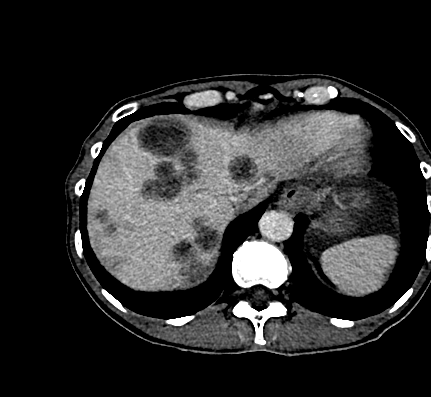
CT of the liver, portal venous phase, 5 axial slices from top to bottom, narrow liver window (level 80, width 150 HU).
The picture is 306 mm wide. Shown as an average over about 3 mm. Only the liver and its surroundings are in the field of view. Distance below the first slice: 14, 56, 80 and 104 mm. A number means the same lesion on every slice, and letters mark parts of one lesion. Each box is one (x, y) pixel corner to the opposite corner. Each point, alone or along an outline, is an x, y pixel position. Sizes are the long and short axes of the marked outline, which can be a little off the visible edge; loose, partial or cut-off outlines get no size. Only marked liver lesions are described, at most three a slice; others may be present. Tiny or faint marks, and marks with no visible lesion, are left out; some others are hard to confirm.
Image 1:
Four focal liver lesions are marked on this slice. (1) Poorly enhancing, hypoattenuating mass lesion in the liver, 61 by 47 mm overall, within (137, 117) to (199, 199). (2) Lobulated hypoattenuating, poorly enhancing mass mostly in the right hepatic lobe, subcapsular, 46 by 27 mm overall, within (172, 219) to (218, 283). (3) 21 by 20 mm round poorly enhancing, hypoattenuating focal lesion in the liver, within (229, 156) to (257, 183). Lesion 1 is hypoattenuating to the liver parenchyma by about 50 HU (45 versus 95 HU). It may consist of adjoining lesions.
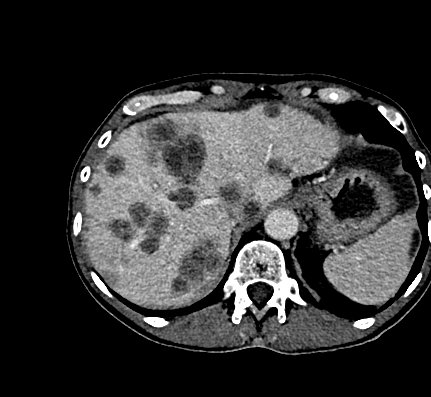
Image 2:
There are eight marked areas on this slice; they are parts of seven liver lesions. (1) Lobulated hypoattenuating, poorly enhancing lesion in the liver, 66 by 42 mm overall, within (145, 119) to (205, 209). (2) 46 by 26 mm poorly enhancing, hypoattenuating lesion mostly in the right hepatic lobe, within (172, 239) to (222, 293). (4a) Hypoattenuating, poorly enhancing part in the right lobe, at (154, 225). This slice passes near its upper end. Lesion 1 measures about 50 HU against about 95 HU in the liver around it. It may consist of adjoining lesions.
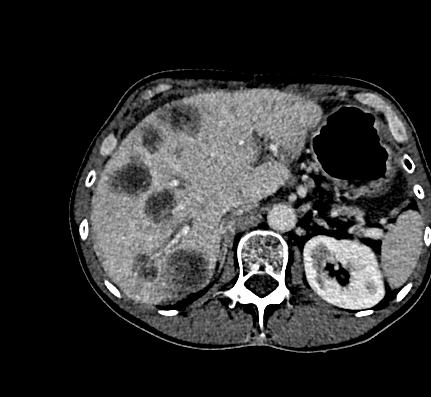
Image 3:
This slice shows three marked areas, which belong to two liver lesions. (2) Lobulated hypoattenuating, poorly enhancing lesion in the right hepatic lobe, toward the back, 55 by 34 mm overall, within (133, 249) to (209, 296). (4a) Hypoattenuating, poorly enhancing part in the right liver lobe, 54 by 30 mm overall, outline 132,156 138,156 148,168 151,176 150,190 152,192 169,189 174,194 176,203 173,210 173,215 172,218 166,223 155,223 148,217 145,212 145,194 130,196 117,192 110,187 109,178 112,173 127,163. (4b) Lobulated hypoattenuating, poorly enhancing part in the liver, 48 by 27 mm overall, within (140, 102) to (201, 151). Lesion 2's attenuation is about 50 HU; the adjacent liver is about 90 HU. It could be a cluster of lesions or two adjacent lesions that have merged.
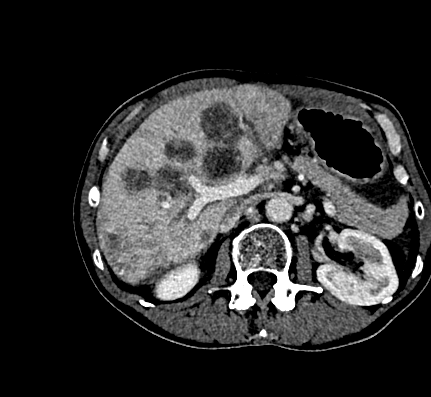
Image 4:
This slice shows at least three marked liver lesions. (4) Poorly enhancing, hypoattenuating lesion in the liver, 95 by 51 mm overall, within (122, 102) to (244, 197). (5) 11 by 10 mm round hypoattenuating lesion in the right liver lobe, within (105, 234) to (118, 248). (6) Hypoattenuating lesion, 8 mm, in the liver, within (202, 232) to (211, 241). Lesion 4 is hypoattenuating to the liver parenchyma by about 50 HU (45 versus 95 HU). It may consist of adjoining lesions.
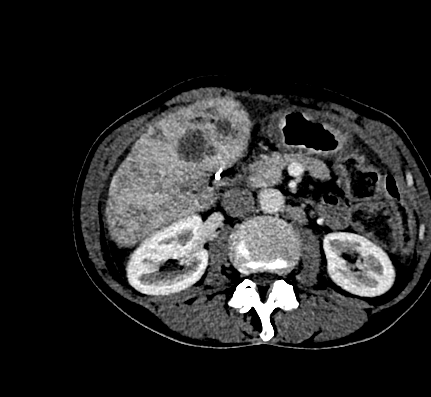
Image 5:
(4) Lobulated hypoattenuating, poorly enhancing mass lesion in the liver. It is larger on the slices above. It is hypoattenuating to the liver parenchyma by about 40 HU (50 versus 90 HU). It may consist of adjoining lesions. Location on the image: (196, 145).
Conclusion: These slices show ten marked liver lesions in both lobes. The largest has a longest axial diameter of 95 mm over all slices, spans 120 mm from top to bottom and holds about 160 mL.